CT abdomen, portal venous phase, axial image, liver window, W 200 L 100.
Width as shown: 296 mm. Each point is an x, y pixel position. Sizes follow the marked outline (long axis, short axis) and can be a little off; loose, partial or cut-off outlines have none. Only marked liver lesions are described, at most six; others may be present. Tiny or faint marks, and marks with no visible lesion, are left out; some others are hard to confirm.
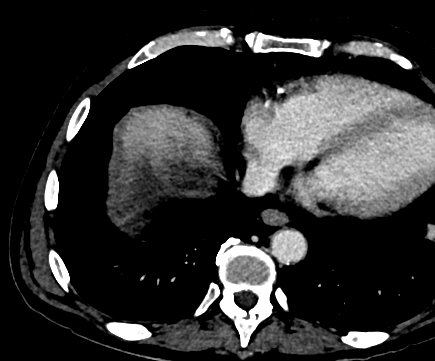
Description: This slice shows a hypoattenuating lesion in the liver. It is hypoattenuating to the liver parenchyma by about 55 HU (40 versus 95 HU). It is partially enhancing, ranging from about 20 to 85 HU. Position: (180, 169).
IMPRESSION: Hypoattenuating lesion in the liver.